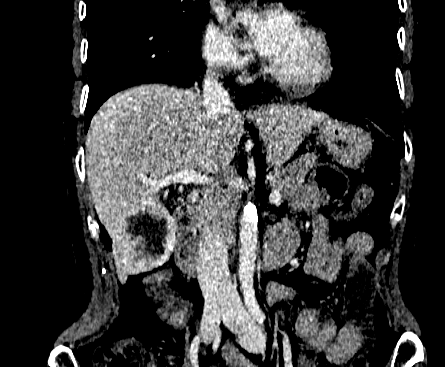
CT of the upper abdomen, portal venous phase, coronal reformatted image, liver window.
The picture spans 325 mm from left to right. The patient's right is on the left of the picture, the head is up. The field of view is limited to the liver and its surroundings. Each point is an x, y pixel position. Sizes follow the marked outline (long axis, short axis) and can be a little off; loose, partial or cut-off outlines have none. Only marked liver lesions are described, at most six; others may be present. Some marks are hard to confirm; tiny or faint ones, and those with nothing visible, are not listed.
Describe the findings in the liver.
Hypoattenuating lesion in the right liver lobe, about 49 x 39 mm.
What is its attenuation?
It measures about 60 HU against about 115 HU in the liver around it. It is partially enhancing.